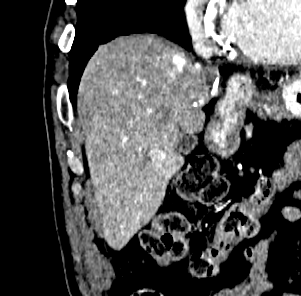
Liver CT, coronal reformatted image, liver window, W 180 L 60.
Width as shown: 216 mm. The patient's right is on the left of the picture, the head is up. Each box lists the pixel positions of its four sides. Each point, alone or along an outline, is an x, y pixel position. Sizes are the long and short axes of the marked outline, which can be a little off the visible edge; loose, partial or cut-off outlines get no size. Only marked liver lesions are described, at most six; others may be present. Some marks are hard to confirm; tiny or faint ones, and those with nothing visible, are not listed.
- Findings: At least two marked liver lesions are seen on this plane. (1) 13 x 12 mm hyperattenuating lesion in the liver, outline (149, 148) (162, 148) (164, 153) (162, 160) (150, 160). (2) 13 x 8 mm hyperattenuating lesion in the liver, outline (173, 56) (180, 56) (181, 58) (185, 58) (184, 70) (177, 70) (177, 63) (173, 62).
- Appearance: Lesion 1's attenuation is about 120 HU; the adjacent liver is about 90 HU.
- Impression: Multiple liver lesions, up to 1.3 cm here.